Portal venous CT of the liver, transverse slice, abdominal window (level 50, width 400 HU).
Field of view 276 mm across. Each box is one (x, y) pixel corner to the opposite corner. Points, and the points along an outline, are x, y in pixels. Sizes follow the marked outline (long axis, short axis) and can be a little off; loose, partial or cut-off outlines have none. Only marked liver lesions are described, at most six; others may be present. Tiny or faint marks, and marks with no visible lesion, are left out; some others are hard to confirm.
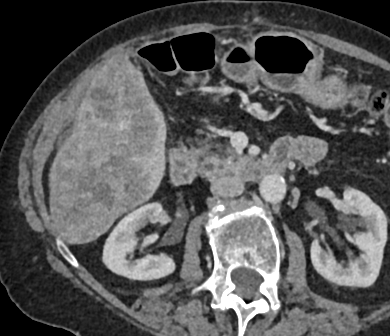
- Findings: Mass mainly in the right lobe, subcapsular, about 134 x 70 mm.
- Appearance: It enhances only in part, measuring from about 35 to 95 HU.
- Position: (51, 57) to (157, 240).
- Impression: Mass, 13.4 cm, mainly in the right lobe.